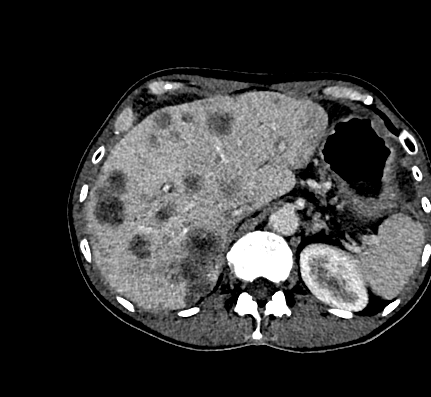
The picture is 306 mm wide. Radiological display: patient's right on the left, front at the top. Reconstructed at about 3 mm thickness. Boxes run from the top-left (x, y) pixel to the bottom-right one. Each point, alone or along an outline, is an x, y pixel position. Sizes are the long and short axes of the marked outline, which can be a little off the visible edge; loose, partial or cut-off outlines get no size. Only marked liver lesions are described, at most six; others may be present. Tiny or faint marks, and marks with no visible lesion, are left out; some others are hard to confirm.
Portal venous abdominal CT, axial slice, liver window.
- Findings: There are ten marked areas on this slice; they are parts of five liver lesions. (1a) Hypoattenuating, poorly enhancing part, 52 x 33 mm, mainly in the right lobe, within (165, 228) to (222, 300). (2a) 40 x 24 mm poorly enhancing, hypoattenuating part in the right hepatic lobe, within (93, 171) to (125, 226). (3) Rounded hypoattenuating, poorly enhancing focal lesion, 20 x 17 mm, in the liver, within (205, 112) to (233, 135). (1b) 18 x 17 mm rounded hypoattenuating, poorly enhancing part in the right hepatic lobe, within (129, 235) to (151, 259). (4) Round poorly enhancing, hypoattenuating lesion, in the liver, at (193, 183). This slice passes near its lower end. (2b) 15 x 13 mm hypoattenuating part in the liver, within (153, 111) to (172, 129).
- Appearance: Part 1a's attenuation is about 50 HU; the adjacent liver is about 90 HU.
- Impression: Multiple liver lesions, up to 5.2 cm here. All are hypoattenuating to the liver.